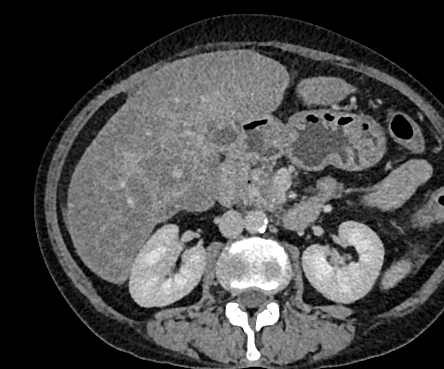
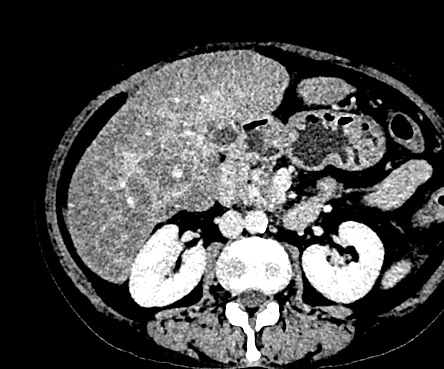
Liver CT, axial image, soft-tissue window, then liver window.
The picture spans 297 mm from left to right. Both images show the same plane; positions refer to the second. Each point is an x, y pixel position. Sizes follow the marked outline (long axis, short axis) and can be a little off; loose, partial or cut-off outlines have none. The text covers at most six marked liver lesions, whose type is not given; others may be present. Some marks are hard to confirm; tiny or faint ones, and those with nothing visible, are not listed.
- Findings: One marked liver lesion appears as at least two separate parts on this slice. (1a) Large faintly hypoattenuating part mainly in the right lobe, subcapsular, at (96, 196). (1b) Mildly hypoattenuating part, in the liver, subcapsular, at (196, 200).
- Appearance: Part 1a's attenuation is about 45 HU; the adjacent liver is about 60 HU. It may consist of adjoining lesions.